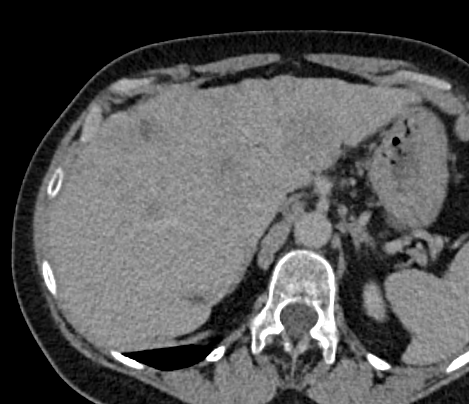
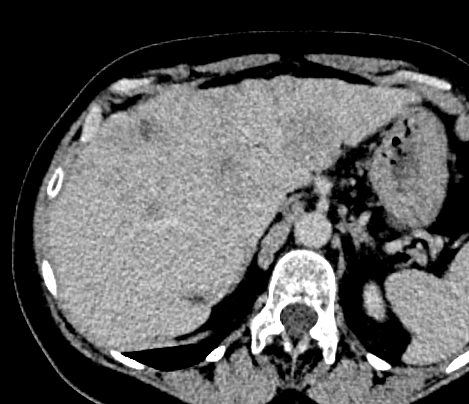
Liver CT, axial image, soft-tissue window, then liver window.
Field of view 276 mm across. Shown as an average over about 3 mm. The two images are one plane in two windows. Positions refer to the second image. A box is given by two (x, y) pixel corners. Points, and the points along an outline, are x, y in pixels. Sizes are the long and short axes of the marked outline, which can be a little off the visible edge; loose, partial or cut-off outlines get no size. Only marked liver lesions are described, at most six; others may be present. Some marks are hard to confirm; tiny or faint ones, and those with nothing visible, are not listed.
- Findings: At least five marked liver lesions are seen on this slice. (1) Round slightly hypoattenuating mass lesion, 32 by 31 mm, mostly in the left hepatic lobe, outline (308, 110) (322, 112) (332, 123) (335, 130) (335, 137) (333, 145) (330, 148) (310, 158) (299, 160) (293, 157) (285, 147) (286, 137) (284, 125) (285, 122) (296, 113). (2) Mildly hypoattenuating focal lesion in the liver, at (224, 165). (3) Hypoattenuating lesion in the right lobe, toward the front, at (148, 129). It is larger on the slices below. (4) 10 by 9 mm rounded hypoattenuating focal lesion in the right hepatic lobe, outline (152, 203) (157, 204) (161, 210) (160, 215) (155, 218) (146, 215) (146, 208). (5) Hypoattenuating focal lesion in the right hepatic lobe, toward the back, at (195, 298). It is larger on the slices above.
- Appearance: Lesion 1's attenuation is about 65 HU; the adjacent liver is about 80 HU.
- Impression: Multiple liver lesions in both lobes. All are hypoattenuating to the liver.